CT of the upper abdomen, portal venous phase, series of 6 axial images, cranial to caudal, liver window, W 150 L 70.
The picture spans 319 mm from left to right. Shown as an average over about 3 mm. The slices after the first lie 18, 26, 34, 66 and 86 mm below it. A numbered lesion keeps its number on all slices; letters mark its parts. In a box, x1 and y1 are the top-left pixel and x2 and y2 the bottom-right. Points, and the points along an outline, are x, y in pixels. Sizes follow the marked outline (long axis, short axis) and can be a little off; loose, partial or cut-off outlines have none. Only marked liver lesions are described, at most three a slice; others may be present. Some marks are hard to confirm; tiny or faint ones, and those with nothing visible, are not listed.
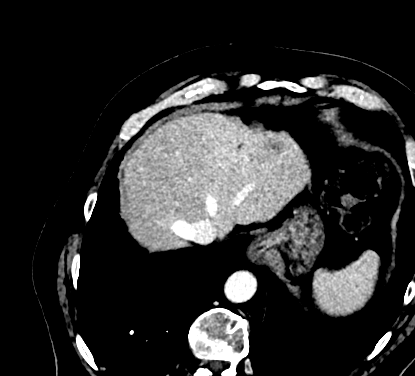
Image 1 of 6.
(1) This slice shows a hypoattenuating lesion in the left hepatic lobe. Its attenuation is about 65 HU; the adjacent liver is about 100 HU. Location on the image: (275, 146).
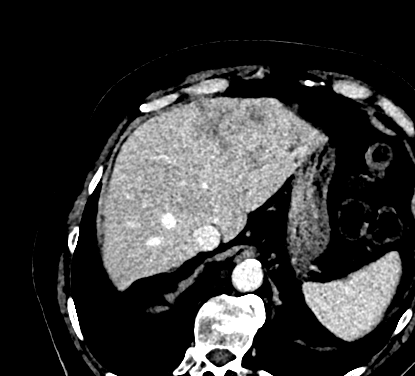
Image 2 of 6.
One marked liver lesion appears as two separate parts on this slice. (2a) Faintly hypoattenuating part, in the left hepatic lobe, at (217, 123). This slice passes near its upper end. (2b) Hypoattenuating part, in the left hepatic lobe, at (255, 163). It is larger on the slices below. Part 2a is hypoattenuating to the liver parenchyma by about 15 HU (80 versus 95 HU). It could be a cluster of lesions or two adjacent lesions that have merged.
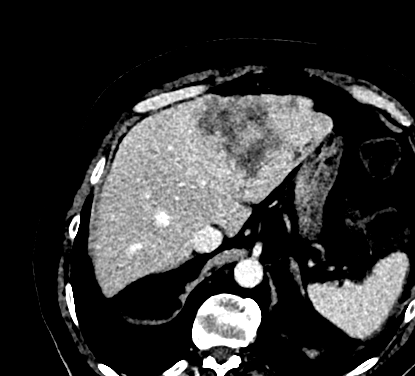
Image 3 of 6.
This slice shows two marked areas that join into one lesion outside it. (2a) 70 x 52 mm hypoattenuating part in the left hepatic lobe, within x1=196 y1=97 x2=282 y2=177. (2b) Hypoattenuating part, 12 x 10 mm, in the left lobe, abutting the liver capsule, within x1=286 y1=97 x2=301 y2=108. Part 2a is hypoattenuating to the liver parenchyma by about 40 HU (60 versus 100 HU).
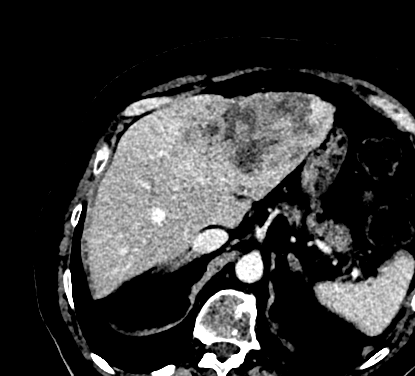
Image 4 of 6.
(2) There is a hypoattenuating lesion in the left liver lobe, measuring about 108 x 57 mm overall. Its attenuation is about 70 HU; the adjacent liver is about 100 HU. It enhances only in part, measuring from about 35 to 95 HU. Position: x1=184 y1=92 x2=322 y2=173.
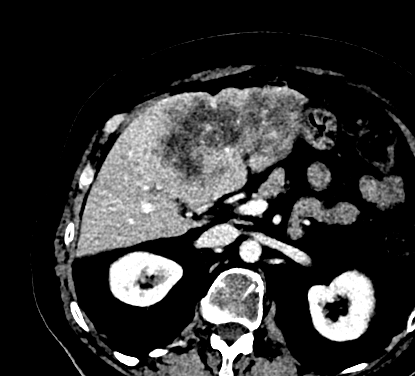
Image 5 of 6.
(2) This slice shows a lobulated hypoattenuating lesion mainly in the left lobe, about 116 x 71 mm overall. It measures about 55 HU against about 95 HU in the liver around it. It enhances only in part, measuring from about 25 to 90 HU. Position: x1=155 y1=90 x2=298 y2=186.
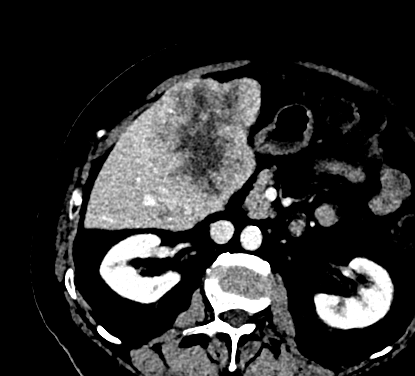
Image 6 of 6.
(2) This slice shows a lobulated hypoattenuating lesion mostly in the left hepatic lobe, about 92 x 72 mm overall. It measures about 55 HU against about 95 HU in the liver around it. It enhances only in part, measuring from about 25 to 90 HU. Position: x1=155 y1=82 x2=250 y2=195.
IMPRESSION: The scan holds two marked liver lesions in the left lobe.